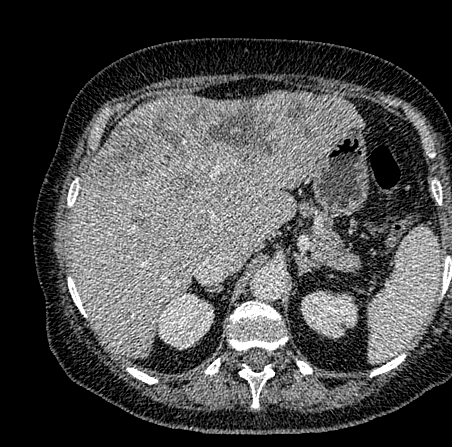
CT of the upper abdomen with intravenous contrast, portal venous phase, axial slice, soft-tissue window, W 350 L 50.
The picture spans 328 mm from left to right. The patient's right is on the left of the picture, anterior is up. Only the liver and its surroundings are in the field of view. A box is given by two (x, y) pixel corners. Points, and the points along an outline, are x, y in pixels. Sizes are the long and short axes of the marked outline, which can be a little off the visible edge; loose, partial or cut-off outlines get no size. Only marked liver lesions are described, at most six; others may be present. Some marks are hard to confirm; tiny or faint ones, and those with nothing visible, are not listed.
FINDINGS: There are four marked areas on this slice; they are parts of three liver lesions. (1) Large hypoattenuating lesion, in the liver, subcapsular, at (246, 127). (2) Hypoattenuating lesion, in the liver, at (183, 183). (3a) Poorly enhancing, hypoattenuating part, 17 by 14 mm, in the left lobe, within (287, 100)-(305, 122). (3b) Hypoattenuating part, 6 mm, in the left hepatic lobe, within (304, 128)-(310, 135). Lesion 1 is hypoattenuating to the liver parenchyma by about 25 HU (60 versus 85 HU). It could be a cluster of lesions or two adjacent lesions that have merged.
IMPRESSION: Multiple liver lesions in both lobes. All are hypoattenuating to the liver.